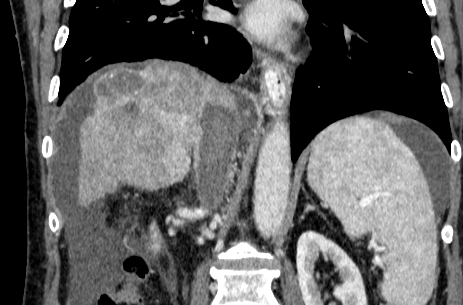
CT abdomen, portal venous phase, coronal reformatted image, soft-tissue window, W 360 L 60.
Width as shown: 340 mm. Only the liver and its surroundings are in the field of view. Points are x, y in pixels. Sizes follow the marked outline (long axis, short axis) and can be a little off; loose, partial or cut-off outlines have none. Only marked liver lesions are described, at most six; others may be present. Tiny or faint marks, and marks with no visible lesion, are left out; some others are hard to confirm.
- Findings: A large hypoattenuating mass lesion is seen mainly in the right lobe, abutting the liver capsule.
- Appearance: It is hypoattenuating to the liver parenchyma by about 20 HU (85 versus 105 HU). It shows heterogeneous contrast enhancement, from about 45 to 120 HU. It may consist of adjoining lesions.
- Position: (155, 84).
- Impression: Large hypoattenuating mass lesion mainly in the right lobe on this plane.